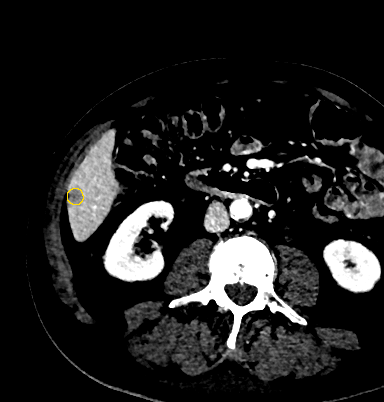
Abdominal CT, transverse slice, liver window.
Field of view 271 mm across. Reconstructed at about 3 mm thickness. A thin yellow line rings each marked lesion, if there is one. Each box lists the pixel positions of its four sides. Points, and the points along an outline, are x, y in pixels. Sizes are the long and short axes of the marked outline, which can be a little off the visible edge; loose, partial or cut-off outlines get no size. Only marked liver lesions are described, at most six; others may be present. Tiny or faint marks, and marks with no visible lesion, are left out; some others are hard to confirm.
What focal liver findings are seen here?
This slice shows a rounded hypoattenuating focal lesion in the right hepatic lobe, about 11 by 11 mm.
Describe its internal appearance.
Its attenuation is about 85 HU; the adjacent liver is about 120 HU.